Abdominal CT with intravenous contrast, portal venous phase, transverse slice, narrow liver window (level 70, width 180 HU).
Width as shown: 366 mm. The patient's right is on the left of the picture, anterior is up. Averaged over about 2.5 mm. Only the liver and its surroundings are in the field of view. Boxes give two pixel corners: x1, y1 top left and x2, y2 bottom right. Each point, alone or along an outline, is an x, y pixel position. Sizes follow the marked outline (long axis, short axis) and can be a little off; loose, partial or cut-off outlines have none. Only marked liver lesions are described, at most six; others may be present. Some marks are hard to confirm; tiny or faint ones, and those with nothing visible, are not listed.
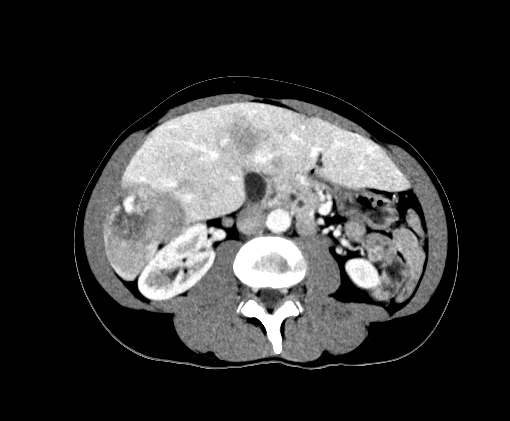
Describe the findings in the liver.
At least two marked liver lesions are seen on this slice. (1) 58 by 43 mm heterogeneously enhancing lesion in the right lobe, outline 137,184 147,185 155,191 168,192 180,202 185,211 186,222 183,230 176,237 170,240 132,242 119,239 111,235 106,215 108,207 124,187. (2) Hypoattenuating focal lesion, mostly in the left hepatic lobe, at (247, 137). This slice passes near its upper end.
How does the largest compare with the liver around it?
Lesion 1 ranges from about 50 to 115 HU.